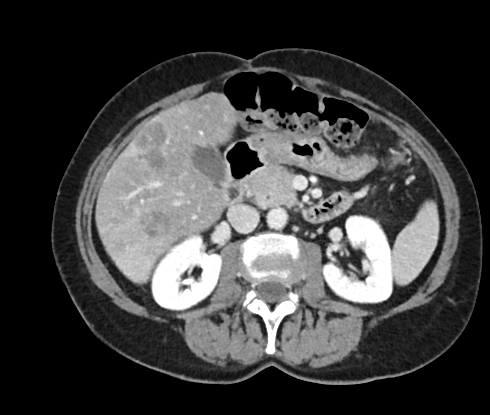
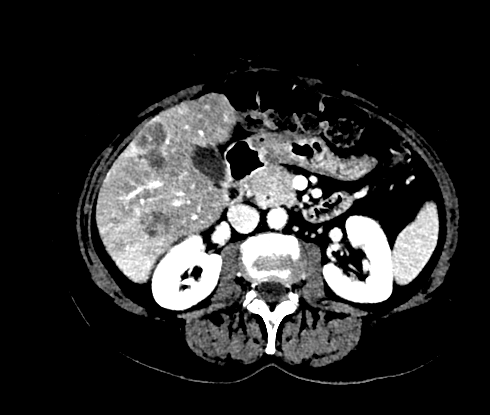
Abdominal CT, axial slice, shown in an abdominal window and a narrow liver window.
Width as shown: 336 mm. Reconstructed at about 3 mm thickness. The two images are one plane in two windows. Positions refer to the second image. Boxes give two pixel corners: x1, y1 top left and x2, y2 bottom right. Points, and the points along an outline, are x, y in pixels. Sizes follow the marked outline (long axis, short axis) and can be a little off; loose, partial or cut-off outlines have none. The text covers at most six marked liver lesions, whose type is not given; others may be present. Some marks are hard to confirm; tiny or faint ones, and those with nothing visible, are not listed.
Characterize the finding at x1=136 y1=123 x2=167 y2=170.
Ovoid hypoattenuating mass lesion in the right lobe, toward the front, about 33 x 21 mm. Its attenuation is about 75 HU; the adjacent liver is about 100 HU.
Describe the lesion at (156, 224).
Hypoattenuating mass lesion in the right lobe. Its attenuation is about 90 HU; the adjacent liver is about 110 HU. Its attenuation is heterogeneous, from about 60 to 120 HU.